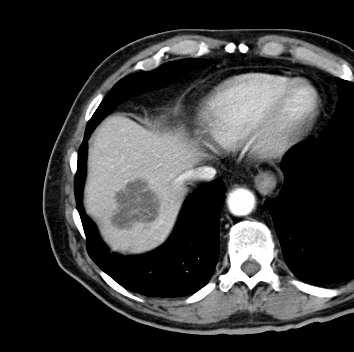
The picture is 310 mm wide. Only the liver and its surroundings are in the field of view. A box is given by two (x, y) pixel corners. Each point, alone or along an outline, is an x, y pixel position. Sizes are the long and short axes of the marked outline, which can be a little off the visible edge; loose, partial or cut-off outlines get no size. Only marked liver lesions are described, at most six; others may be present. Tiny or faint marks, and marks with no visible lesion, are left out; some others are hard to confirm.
Portal venous liver CT, axial slice, soft-tissue window, W 350 L 50.
FINDINGS: Poorly enhancing, hypoattenuating mass lesion in the right liver lobe, about 4.8 x 4.1 cm. It is hypoattenuating to the liver parenchyma by about 80 HU (35 versus 115 HU). Outline: (136, 179) (142, 179) (146, 181) (148, 186) (159, 198) (160, 204) (158, 214) (155, 219) (149, 222) (138, 222) (129, 228) (116, 227) (111, 222) (111, 217) (117, 205) (115, 200) (115, 194) (122, 189) (128, 182).
Impression: Poorly enhancing, hypoattenuating mass lesion in the right liver lobe, 4.8 cm on this slice.